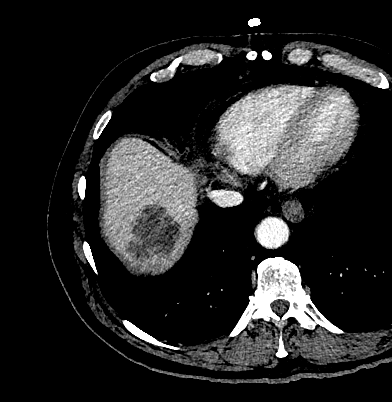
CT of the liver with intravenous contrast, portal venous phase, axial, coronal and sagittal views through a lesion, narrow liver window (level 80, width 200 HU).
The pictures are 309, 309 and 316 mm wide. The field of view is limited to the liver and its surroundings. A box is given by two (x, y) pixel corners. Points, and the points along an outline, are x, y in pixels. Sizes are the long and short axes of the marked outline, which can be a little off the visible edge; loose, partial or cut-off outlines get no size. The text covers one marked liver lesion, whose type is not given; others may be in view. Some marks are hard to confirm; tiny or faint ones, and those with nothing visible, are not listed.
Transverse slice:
Round hypoattenuating mass in the right hepatic lobe, about 46 by 39 mm. It measures about 40 HU against about 100 HU in the liver around it. It is well circumscribed. Its edge follows (151, 205) (158, 205) (163, 207) (166, 212) (178, 223) (180, 234) (173, 250) (170, 253) (154, 255) (146, 259) (138, 259) (133, 257) (127, 250) (127, 245) (132, 235) (131, 226) (132, 222) (140, 212) (145, 207).
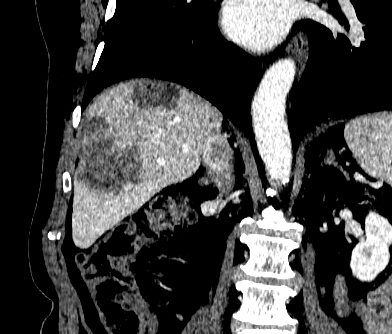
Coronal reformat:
39 by 26 mm. Its edge follows (141, 78) (159, 78) (174, 82) (179, 87) (179, 97) (176, 101) (176, 106) (173, 109) (168, 110) (160, 109) (159, 107) (155, 107) (154, 109) (141, 109) (140, 107) (136, 106) (131, 98) (132, 85) (134, 82).
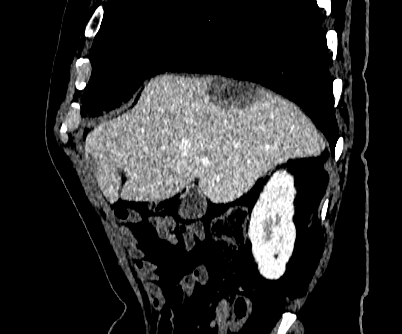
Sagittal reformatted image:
42 by 26 mm. Outline: (218, 76) (221, 76) (222, 78) (242, 79) (243, 81) (253, 82) (257, 85) (259, 90) (258, 100) (250, 106) (243, 107) (242, 109) (223, 109) (222, 107) (213, 103) (207, 94) (208, 84) (212, 79) (217, 78).
IMPRESSION: The lesion has a longest axial diameter of 46 mm over all slices, spans 28 mm from top to bottom and holds about 25 mL.